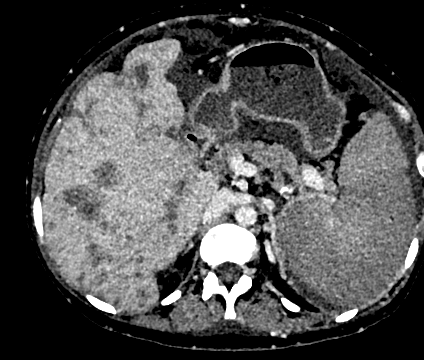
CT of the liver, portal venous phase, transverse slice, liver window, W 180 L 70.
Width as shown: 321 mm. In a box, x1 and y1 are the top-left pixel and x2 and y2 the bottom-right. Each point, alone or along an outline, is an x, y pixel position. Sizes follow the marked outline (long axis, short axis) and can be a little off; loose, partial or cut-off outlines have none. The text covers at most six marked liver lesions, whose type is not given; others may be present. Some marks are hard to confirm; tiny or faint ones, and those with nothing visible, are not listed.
FINDINGS: This slice shows at least eight marked areas, which belong to at least five liver lesions. (1a) Lobulated hypoattenuating part, in the liver, at (136, 79). It is larger on the slices above. (1b) Poorly enhancing, hypoattenuating part, in the right hepatic lobe, at (87, 202). This slice passes near its lower end. (1c) Round hypoattenuating part, in the right hepatic lobe, at (107, 175). It is larger on the slices above. (1d) Hypoattenuating part, in the right liver lobe, toward the back, at (97, 255). This slice passes near its lower end. (2) Hypoattenuating, poorly enhancing focal lesion in the liver, at (175, 133). (3) 21 by 11 mm hypoattenuating, poorly enhancing lesion mainly in the right lobe, within x1=162 y1=201 x2=176 y2=228. Part 1a's attenuation is about 65 HU; the adjacent liver is about 95 HU. It is partially enhancing, ranging from about 30 to 95 HU. Its outline is notched, as when neighboring lesions touch.
Summary: Multiple liver lesions. All are hypoattenuating to the liver.